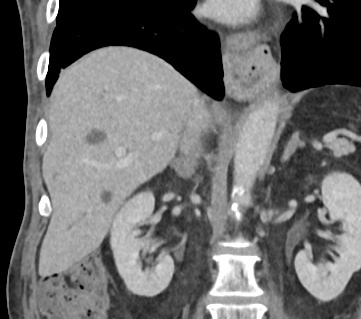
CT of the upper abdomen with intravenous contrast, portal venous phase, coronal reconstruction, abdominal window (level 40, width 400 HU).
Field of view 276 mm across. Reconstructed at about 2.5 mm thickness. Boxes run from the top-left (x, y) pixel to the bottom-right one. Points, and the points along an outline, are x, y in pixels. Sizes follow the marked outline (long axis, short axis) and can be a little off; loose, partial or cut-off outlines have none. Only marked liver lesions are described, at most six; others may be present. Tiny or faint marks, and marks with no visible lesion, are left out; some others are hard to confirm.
Two marked liver lesions are seen on this plane. (1) 16 by 12 mm oval hypoattenuating lesion in the right liver lobe, within (85, 129) to (106, 144). (2) 10 by 9 mm round hypoattenuating lesion in the right liver lobe, within (100, 191) to (112, 203). Lesion 1 measures about 25 HU against about 100 HU in the liver around it. It is well defined.